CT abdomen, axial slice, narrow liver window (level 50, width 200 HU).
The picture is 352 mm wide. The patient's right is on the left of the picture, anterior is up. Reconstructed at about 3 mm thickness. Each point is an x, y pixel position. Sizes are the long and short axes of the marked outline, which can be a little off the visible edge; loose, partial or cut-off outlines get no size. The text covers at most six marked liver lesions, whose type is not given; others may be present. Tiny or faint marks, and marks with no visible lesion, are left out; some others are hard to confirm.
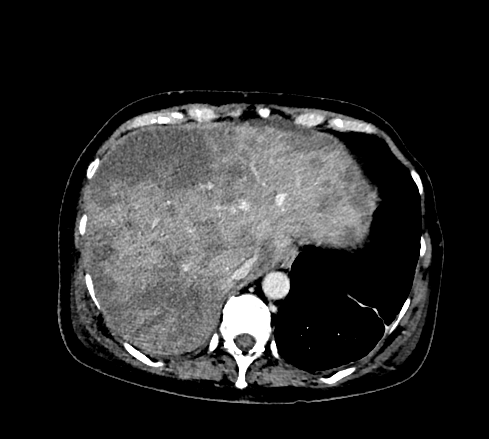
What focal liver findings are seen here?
There are at least five marked areas on this slice; they are parts of at least three liver lesions. (1a) Large hypoattenuating part, mostly in the right hepatic lobe, at (164, 313). (1b) Large hypoattenuating part, in the liver, at (176, 159). (1c) Large faintly hypoattenuating part, in the liver, at (210, 242). (2) Hypoattenuating lesion, in the left lobe, at (359, 198). (3) Hypoattenuating lesion in the liver, at (171, 208).
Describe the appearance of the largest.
Part 1a's attenuation is about 40 HU; the adjacent liver is about 60 HU. It may consist of adjoining lesions.